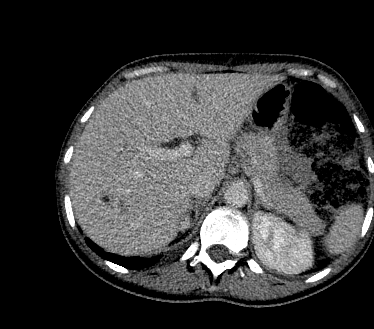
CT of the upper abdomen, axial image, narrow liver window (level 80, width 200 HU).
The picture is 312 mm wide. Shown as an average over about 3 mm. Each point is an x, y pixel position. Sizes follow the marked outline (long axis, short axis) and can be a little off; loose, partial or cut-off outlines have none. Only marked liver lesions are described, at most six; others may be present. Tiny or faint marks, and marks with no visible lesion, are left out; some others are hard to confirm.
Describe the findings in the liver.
Hypoattenuating lesion in the right lobe. This slice passes near its upper end.
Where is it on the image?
Location on the image: (106, 198).